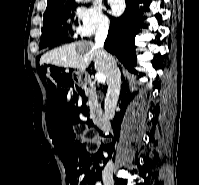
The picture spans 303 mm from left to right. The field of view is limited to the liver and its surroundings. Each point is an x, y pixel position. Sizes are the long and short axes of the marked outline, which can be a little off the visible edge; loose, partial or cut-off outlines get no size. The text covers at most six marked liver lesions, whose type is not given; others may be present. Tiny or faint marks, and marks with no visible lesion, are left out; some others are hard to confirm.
Liver CT, portal venous phase, sagittal reformat, liver window, W 150 L 80.
There is a rounded hypoattenuating lesion mostly in the left hepatic lobe, measuring about 2.5 x 2.3 cm. Its attenuation is about 90 HU; the adjacent liver is about 120 HU.